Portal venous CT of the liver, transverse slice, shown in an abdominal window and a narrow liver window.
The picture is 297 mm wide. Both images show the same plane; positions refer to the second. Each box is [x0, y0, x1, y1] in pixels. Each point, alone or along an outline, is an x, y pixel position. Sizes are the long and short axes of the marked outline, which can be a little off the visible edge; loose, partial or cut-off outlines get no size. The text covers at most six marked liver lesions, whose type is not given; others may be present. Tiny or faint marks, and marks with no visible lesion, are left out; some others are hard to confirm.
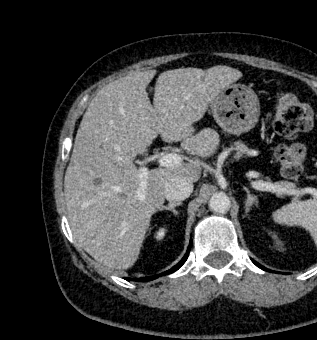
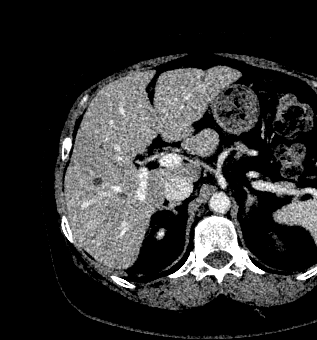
Two focal liver lesions are marked on this slice. (1) 9 mm hypoattenuating lesion in the right lobe, outline 98,177 102,181 99,185 95,185 93,183 93,180. (2) Hypoattenuating focal lesion, 5 mm, in the left lobe, outline 203,76 204,80 201,80 201,77. At this size, both are too small to characterize.